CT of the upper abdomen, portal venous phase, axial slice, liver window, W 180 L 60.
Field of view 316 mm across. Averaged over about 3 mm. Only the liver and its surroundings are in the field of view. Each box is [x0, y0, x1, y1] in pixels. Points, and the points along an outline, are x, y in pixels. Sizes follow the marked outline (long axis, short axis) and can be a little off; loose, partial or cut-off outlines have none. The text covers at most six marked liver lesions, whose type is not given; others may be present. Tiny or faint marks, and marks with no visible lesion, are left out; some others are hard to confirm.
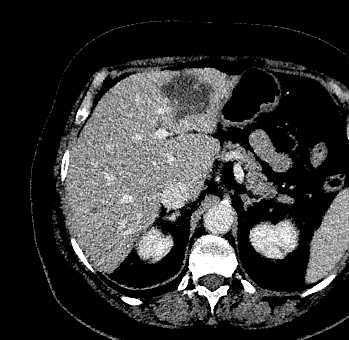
Two marked liver lesions are seen on this slice. (1) Round hypoattenuating mass lesion, 4.8 x 4.4 cm, in the left lobe, within [161, 72, 213, 120]. (2) 0.6 cm hypoattenuating lesion in the right hepatic lobe, within [91, 207, 97, 212]. Lesion 2 is too small to characterize. Lesion 1 is hypoattenuating to the liver parenchyma by about 50 HU (30 versus 80 HU).